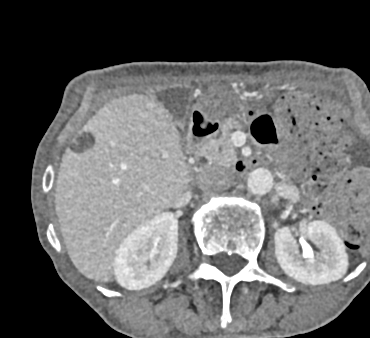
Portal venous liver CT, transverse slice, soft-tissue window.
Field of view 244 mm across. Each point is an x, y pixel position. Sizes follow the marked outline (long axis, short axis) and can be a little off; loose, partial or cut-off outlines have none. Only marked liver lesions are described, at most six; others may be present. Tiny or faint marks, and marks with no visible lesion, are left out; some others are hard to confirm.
Findings: An ovoid hypoattenuating lesion is seen in the right lobe; it measures about 17 by 12 mm on this slice. It is hypoattenuating to the liver parenchyma by about 90 HU (35 versus 125 HU). It is well circumscribed.
IMPRESSION: Ovoid hypoattenuating lesion in the right lobe, up to 1.7 cm here.